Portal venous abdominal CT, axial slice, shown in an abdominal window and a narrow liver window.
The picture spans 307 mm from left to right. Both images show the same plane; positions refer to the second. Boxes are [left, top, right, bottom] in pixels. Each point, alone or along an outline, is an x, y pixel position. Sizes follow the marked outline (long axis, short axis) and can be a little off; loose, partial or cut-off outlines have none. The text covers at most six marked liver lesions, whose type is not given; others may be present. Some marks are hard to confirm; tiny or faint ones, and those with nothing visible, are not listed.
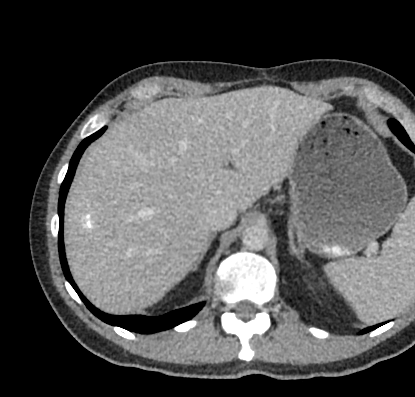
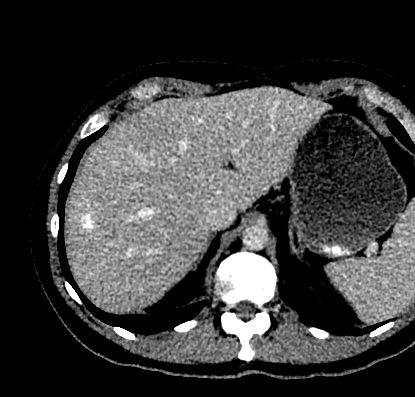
On this image: There is a hyperattenuating lesion in the right lobe. It is larger on the slices above. Location on the image: (86, 223).
Summary: Hyperattenuating lesion in the right lobe on this slice.